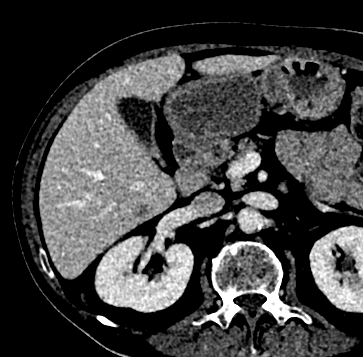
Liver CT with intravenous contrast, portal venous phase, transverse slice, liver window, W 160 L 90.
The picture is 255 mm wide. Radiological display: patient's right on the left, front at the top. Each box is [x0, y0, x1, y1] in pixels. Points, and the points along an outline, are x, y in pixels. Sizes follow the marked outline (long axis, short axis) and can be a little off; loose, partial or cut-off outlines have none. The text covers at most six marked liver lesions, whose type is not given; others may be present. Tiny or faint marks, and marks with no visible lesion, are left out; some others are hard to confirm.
- Findings: This slice shows a hypoattenuating lesion in the right lobe, about 1.2 x 1.0 cm.
- Appearance: It is hypoattenuating to the liver parenchyma by about 35 HU (70 versus 105 HU).
- Position: Its edge follows 138,204 144,204 148,208 147,214 143,217 136,217 132,213 133,209.
- Impression: Hypoattenuating lesion, 1.2 cm, in the right lobe.